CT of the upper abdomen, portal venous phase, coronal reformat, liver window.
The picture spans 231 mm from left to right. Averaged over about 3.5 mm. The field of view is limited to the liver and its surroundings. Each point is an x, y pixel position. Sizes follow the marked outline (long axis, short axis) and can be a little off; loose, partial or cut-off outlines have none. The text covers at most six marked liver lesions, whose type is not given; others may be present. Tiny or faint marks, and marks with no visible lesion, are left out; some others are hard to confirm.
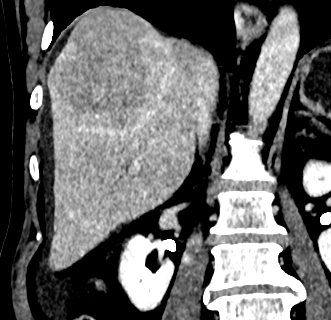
This plane shows a hypoattenuating lesion in the right liver lobe, subcapsular, about 85 by 67 mm. It measures about 90 HU against about 110 HU in the liver around it.